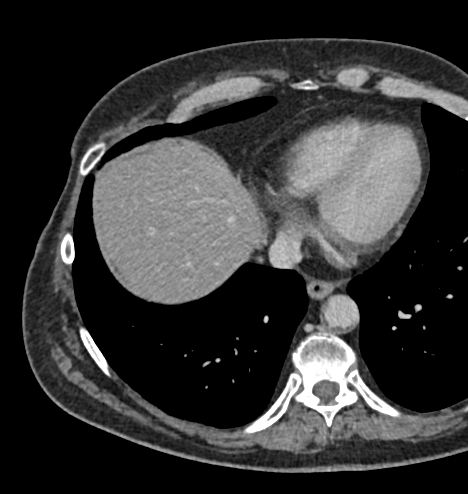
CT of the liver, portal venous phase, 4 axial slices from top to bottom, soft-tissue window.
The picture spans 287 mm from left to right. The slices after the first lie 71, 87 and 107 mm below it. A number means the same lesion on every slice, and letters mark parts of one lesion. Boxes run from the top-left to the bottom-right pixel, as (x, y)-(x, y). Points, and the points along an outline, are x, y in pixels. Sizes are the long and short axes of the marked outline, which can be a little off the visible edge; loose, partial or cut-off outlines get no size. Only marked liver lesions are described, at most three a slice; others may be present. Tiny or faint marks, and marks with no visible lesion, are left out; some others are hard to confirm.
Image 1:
No marked lesion here.
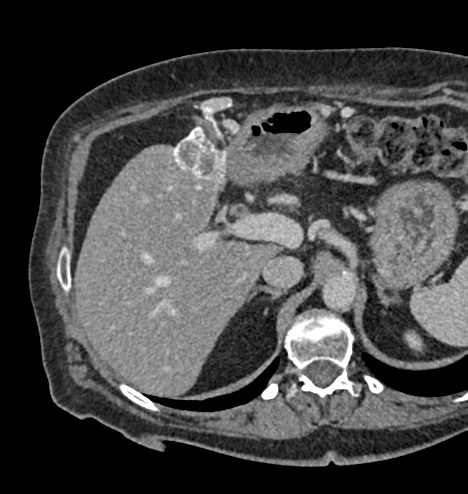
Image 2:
(1) This slice shows a heterogeneous lesion in the liver, subcapsular, about 3.3 x 2.3 cm. It is heterogeneous, ranging from about 35 to 160 HU. A markedly hyperattenuating focus of over 300 HU lies within it at (191, 136). Its bounding box is (176, 133)-(222, 181).
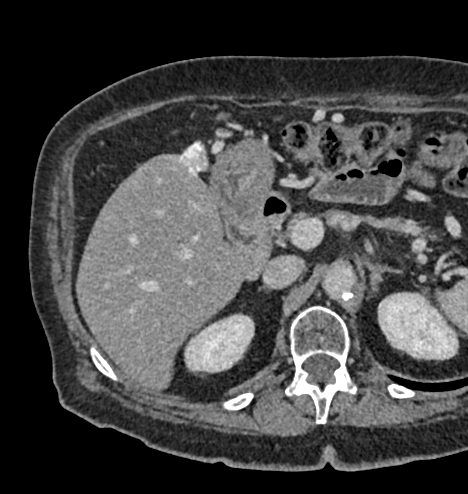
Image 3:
(1) Hyperattenuating focal lesion in the liver. This slice passes near its lower end. It is hyperattenuating to the liver parenchyma by about 75 HU (150 versus 75 HU). Position: (194, 154).
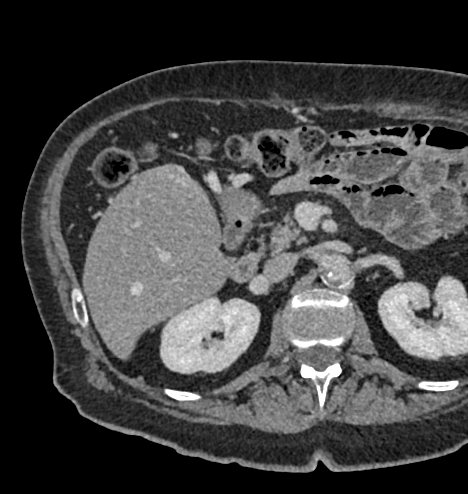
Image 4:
No liver lesion is outlined on this slice.
Impression: These slices show one marked liver lesion.